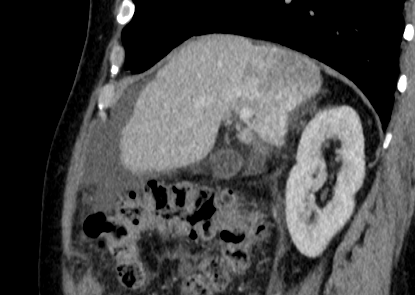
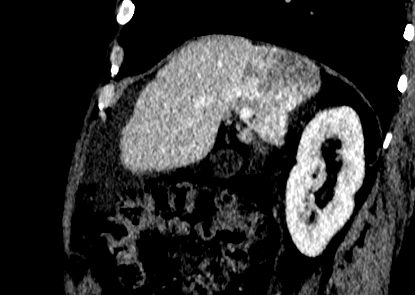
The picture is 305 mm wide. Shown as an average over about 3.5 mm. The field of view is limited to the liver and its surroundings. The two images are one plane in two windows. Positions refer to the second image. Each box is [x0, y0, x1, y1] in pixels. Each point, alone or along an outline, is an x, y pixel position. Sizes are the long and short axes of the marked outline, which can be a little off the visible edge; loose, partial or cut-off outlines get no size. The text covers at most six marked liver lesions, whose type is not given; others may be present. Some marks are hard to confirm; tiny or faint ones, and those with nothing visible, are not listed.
Portal venous CT of the liver, sagittal reformatted image, soft-tissue window, then liver window.
Description: This plane shows a hypoattenuating mass lesion mainly in the right lobe, subcapsular. Its attenuation is about 85 HU; the adjacent liver is about 110 HU. It shows heterogeneous contrast enhancement, from about 55 to 115 HU. Location on the image: (279, 71).
Impression: Hypoattenuating mass lesion mainly in the right lobe.